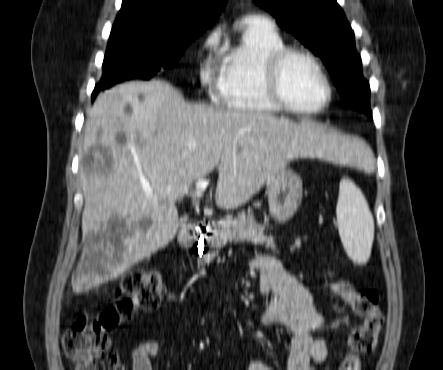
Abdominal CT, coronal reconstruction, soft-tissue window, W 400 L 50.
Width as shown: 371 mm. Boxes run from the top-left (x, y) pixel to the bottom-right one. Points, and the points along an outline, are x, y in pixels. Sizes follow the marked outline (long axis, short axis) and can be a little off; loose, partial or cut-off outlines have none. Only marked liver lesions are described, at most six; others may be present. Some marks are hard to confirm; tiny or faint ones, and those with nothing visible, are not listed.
On this image: There are five marked areas on this plane; they are parts of four liver lesions. (1) Large hypoattenuating mass, in the right hepatic lobe, abutting the liver capsule, at (106, 248). (2a) Hypoattenuating part, in the right liver lobe, at (99, 159). (2b) Hypoattenuating part, in the right hepatic lobe, at (138, 140). (3) Hypoattenuating lesion, in the right liver lobe, at (128, 109). Only its margin lies in this plane. (4) 6 mm hypoattenuating focal lesion in the right liver lobe, within (139, 95) to (143, 100). Lesion 4 is too small to characterize. Lesion 1's attenuation is about 40 HU; the adjacent liver is about 105 HU. It is heterogeneous, ranging from about 10 to 100 HU. Its outline is notched, as when neighboring lesions touch.
IMPRESSION: Multiple liver lesions in the right lobe. All are hypoattenuating to the liver.